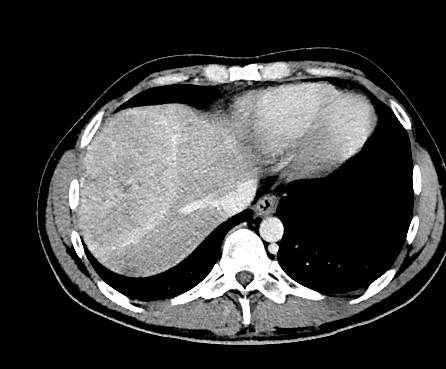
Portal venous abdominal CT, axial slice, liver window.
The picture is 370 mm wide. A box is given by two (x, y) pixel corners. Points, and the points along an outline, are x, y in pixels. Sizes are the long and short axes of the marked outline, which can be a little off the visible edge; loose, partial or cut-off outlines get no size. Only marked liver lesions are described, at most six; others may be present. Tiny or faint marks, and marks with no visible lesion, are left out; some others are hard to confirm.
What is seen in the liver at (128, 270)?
Hypoattenuating focal lesion in the right hepatic lobe, posteriorly, subcapsular.
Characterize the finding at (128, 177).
Large nearly isoattenuating lesion mostly in the right hepatic lobe. It measures about 90 HU against about 85 HU in the liver around it.